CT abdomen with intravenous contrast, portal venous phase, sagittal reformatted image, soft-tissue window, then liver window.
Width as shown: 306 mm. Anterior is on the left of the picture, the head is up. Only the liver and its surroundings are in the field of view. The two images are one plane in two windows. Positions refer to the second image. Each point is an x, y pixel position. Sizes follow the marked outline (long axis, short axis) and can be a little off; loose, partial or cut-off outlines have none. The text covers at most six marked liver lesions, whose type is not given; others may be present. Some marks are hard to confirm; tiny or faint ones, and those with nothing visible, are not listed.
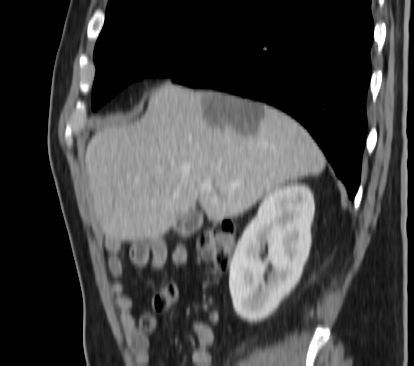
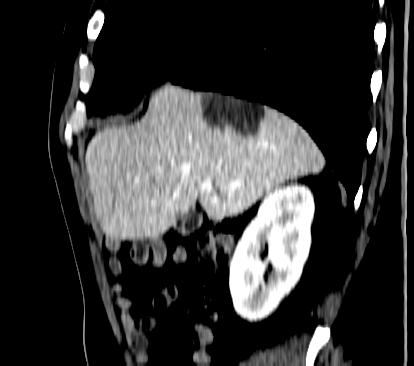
On this image: An ovoid hypoattenuating mass is seen in the right liver lobe; it measures about 49 by 31 mm on this plane. It measures about 25 HU against about 95 HU in the liver around it. It is well circumscribed.
Impression: Ovoid hypoattenuating mass in the right liver lobe, up to 4.9 cm here.